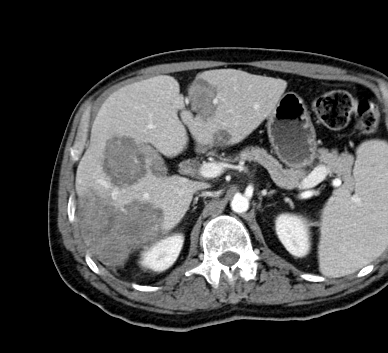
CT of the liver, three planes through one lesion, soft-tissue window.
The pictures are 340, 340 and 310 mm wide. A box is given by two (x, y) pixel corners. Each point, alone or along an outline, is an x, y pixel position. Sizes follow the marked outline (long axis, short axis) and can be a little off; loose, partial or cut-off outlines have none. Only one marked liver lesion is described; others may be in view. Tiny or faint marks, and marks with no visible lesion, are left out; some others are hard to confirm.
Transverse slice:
A hypoattenuating lesion is seen in the left hepatic lobe; it measures about 17 x 14 mm on this slice. It is hypoattenuating to the liver parenchyma by about 75 HU (50 versus 125 HU). Its margin is well defined. Location on the image: (213, 130)-(231, 145).
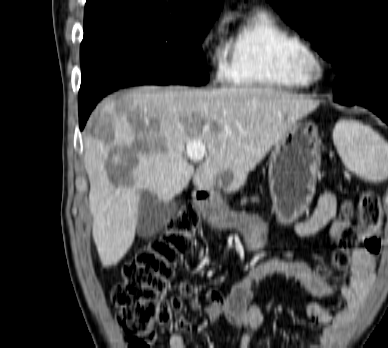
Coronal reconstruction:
21 x 17 mm. Its bounding box is (213, 168)-(233, 187).
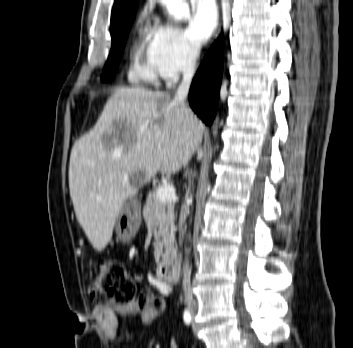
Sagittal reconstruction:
19 x 16 mm. Location on the image: (129, 168)-(146, 187).
Conclusion: The lesion spans 18 mm transverse, 16 mm anteroposterior and 18 mm craniocaudal, volume about 2.8 mL.